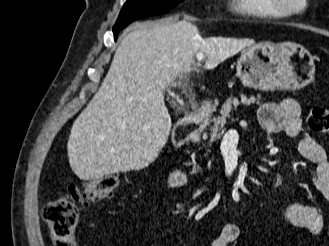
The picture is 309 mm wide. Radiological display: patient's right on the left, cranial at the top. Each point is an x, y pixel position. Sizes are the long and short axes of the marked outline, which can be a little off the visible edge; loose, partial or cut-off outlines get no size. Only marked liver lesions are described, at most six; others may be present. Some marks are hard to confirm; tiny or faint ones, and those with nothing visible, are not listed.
Abdominal CT, portal venous phase, coronal reconstruction, soft-tissue window.
Findings: No liver lesion is outlined on this plane. The liver measures about 100 HU.